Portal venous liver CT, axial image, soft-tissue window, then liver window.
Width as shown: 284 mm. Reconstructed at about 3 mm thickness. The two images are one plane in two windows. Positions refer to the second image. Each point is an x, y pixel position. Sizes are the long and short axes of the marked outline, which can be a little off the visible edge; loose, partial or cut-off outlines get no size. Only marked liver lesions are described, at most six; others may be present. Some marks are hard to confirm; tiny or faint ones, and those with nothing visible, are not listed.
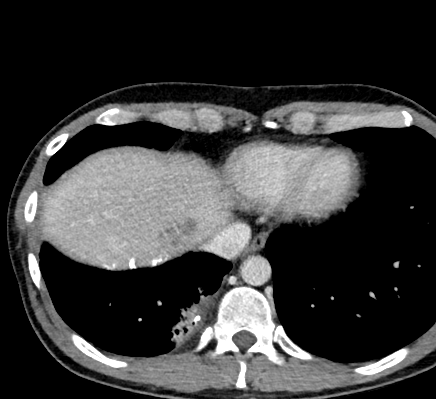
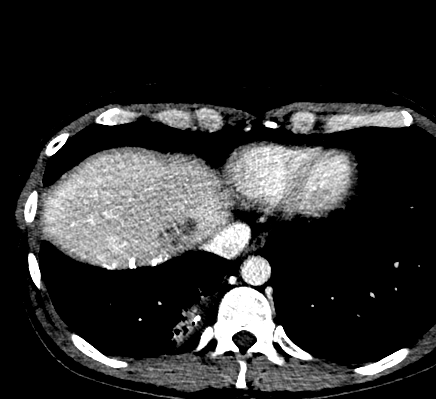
Findings: There is a hypoattenuating focal lesion in the liver. It is hypoattenuating to the liver parenchyma by about 40 HU (75 versus 115 HU). It lies at (175, 236).
Conclusion: Hypoattenuating focal lesion in the liver on this slice.